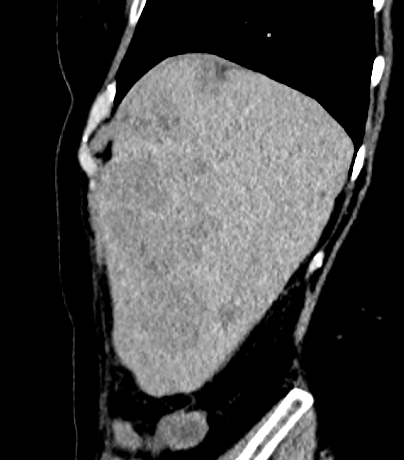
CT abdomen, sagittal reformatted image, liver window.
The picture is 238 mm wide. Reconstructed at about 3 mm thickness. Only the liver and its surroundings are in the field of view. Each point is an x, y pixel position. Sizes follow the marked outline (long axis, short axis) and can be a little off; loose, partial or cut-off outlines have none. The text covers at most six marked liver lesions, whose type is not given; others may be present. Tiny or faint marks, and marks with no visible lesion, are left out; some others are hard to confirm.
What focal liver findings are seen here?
This plane shows at least five marked areas, which belong to at least four liver lesions. (1a) Large slightly hypoattenuating part, in the right liver lobe, at (137, 184). (1b) Heterogeneous part, in the right hepatic lobe, at (155, 116). (2) 2.3 x 1.8 cm hypoattenuating focal lesion in the right liver lobe, at (212, 74). (3) Hypoattenuating focal lesion, 1.3 x 1.0 cm, in the right liver lobe, at (227, 313). (4) 1.0 x 0.8 cm round hypoattenuating lesion in the right lobe, at (200, 167).
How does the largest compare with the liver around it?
Part 1a's attenuation is about 65 HU; the adjacent liver is about 75 HU. Its outline is notched, as when neighboring lesions touch.